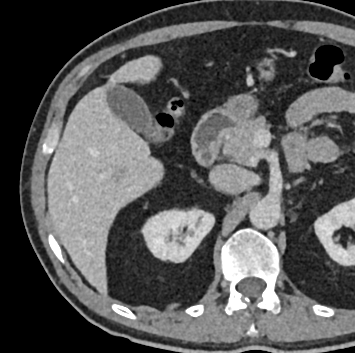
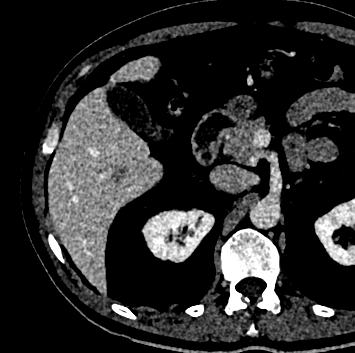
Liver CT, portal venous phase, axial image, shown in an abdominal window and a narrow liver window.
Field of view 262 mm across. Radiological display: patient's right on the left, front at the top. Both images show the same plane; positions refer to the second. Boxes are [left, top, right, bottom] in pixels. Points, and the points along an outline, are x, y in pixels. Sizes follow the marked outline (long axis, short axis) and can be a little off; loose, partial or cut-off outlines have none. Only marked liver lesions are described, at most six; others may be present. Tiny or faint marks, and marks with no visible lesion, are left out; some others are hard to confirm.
Description: There is an oval hypoattenuating lesion in the right liver lobe, measuring about 14 by 11 mm. It measures about 75 HU against about 105 HU in the liver around it. Location on the image: [110, 167, 126, 183].
Conclusion: Oval hypoattenuating lesion, 1.4 cm, in the right liver lobe.